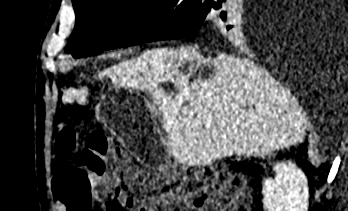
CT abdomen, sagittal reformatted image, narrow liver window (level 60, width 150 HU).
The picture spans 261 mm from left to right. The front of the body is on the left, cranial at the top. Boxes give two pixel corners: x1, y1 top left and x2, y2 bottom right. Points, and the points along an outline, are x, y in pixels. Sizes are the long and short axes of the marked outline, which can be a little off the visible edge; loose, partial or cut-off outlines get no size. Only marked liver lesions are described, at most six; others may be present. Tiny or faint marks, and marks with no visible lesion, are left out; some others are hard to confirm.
Hypoattenuating mass in the right hepatic lobe. It measures about 60 HU against about 90 HU in the liver around it. It is heterogeneous, ranging from about 15 to 105 HU. It lies at (178, 77).